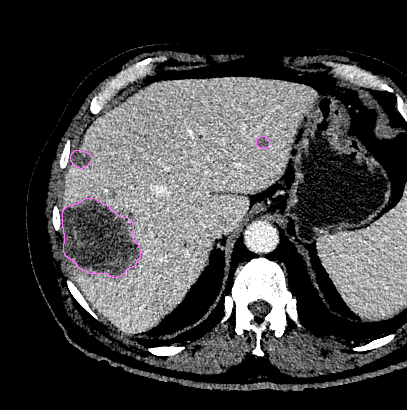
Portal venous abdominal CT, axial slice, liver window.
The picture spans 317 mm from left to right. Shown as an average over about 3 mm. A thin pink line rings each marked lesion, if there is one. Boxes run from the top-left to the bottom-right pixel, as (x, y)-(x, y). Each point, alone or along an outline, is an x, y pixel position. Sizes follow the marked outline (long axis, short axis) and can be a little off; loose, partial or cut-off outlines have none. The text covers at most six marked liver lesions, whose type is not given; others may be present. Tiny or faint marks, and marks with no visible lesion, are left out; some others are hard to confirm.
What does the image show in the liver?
This slice shows three marked liver lesions. (1) 6.9 x 5.2 cm ovoid poorly enhancing, hypoattenuating lesion in the right lobe, at (98, 240). (2) Hypoattenuating, poorly enhancing lesion, 1.6 x 1.2 cm, in the right hepatic lobe, at (80, 159). (3) Round hypoattenuating, poorly enhancing lesion, 1.0 x 0.9 cm, in the left liver lobe, at (262, 142).
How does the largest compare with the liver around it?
Lesion 1 is hypoattenuating to the liver parenchyma by about 60 HU (35 versus 95 HU).